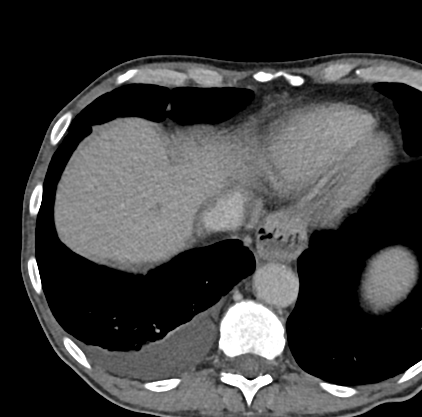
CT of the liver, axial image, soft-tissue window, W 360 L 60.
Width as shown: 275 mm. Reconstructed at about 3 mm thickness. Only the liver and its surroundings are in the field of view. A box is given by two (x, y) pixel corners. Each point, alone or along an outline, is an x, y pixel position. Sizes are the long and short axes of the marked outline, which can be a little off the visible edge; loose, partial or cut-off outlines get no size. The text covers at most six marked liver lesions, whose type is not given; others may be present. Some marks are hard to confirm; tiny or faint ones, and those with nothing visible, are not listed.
On this image: There is a hypoattenuating focal lesion in the liver, measuring about 7 mm. Outline: (157, 203) (161, 205) (161, 209) (158, 213) (155, 213) (152, 208).
Impression: Hypoattenuating focal lesion in the liver, 7 mm on this slice.